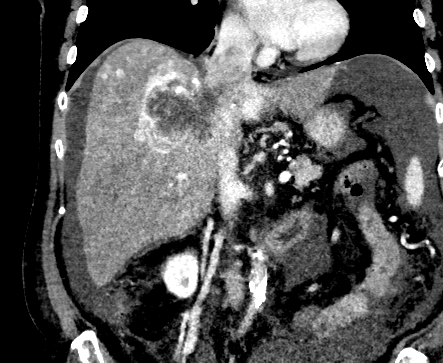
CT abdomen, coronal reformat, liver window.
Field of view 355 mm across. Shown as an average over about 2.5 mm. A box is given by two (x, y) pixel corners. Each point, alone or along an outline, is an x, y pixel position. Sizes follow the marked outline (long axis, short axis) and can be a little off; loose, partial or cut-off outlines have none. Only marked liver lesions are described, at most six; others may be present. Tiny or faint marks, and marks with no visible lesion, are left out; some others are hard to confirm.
FINDINGS: One marked liver lesion appears as at least two separate parts on this plane. (1a) Large lobulated hypoattenuating part in the liver, at (186, 104). (1b) Hyperattenuating part in the liver, at (250, 103). Part 1a measures about 50 HU against about 90 HU in the liver around it. It is heterogeneous, ranging from about 15 to 115 HU. It could be a cluster of lesions or two adjacent lesions that have merged.